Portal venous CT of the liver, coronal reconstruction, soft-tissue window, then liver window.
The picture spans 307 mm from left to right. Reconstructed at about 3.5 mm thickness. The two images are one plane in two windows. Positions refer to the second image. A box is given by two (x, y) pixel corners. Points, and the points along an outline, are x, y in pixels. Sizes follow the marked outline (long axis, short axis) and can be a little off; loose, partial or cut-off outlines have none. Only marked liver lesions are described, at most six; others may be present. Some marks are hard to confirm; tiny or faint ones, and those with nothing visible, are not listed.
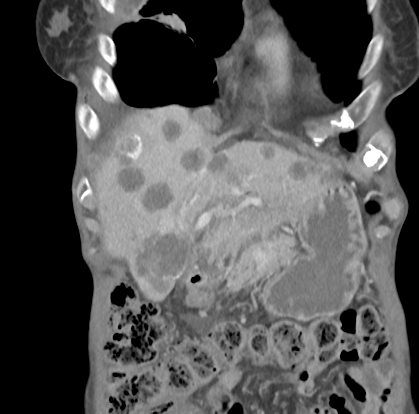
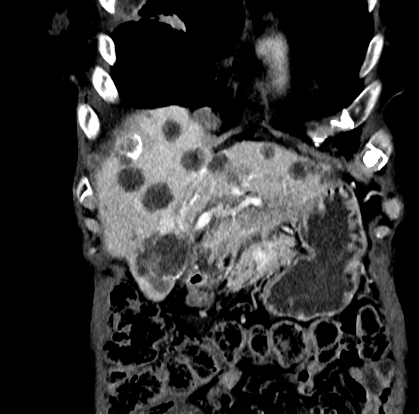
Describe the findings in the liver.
Seven focal liver lesions are marked on this plane. (1) 47 x 41 mm hypoattenuating, poorly enhancing mass in the liver, outline (155, 233) (157, 235) (173, 235) (178, 236) (179, 238) (189, 239) (194, 246) (194, 254) (189, 267) (184, 269) (177, 275) (171, 277) (169, 288) (164, 293) (159, 293) (158, 291) (153, 290) (145, 277) (138, 275) (135, 269) (136, 248) (142, 240) (154, 235). (2) Hypoattenuating lesion, mainly in the right lobe, at (158, 196). (3) Hypoattenuating focal lesion in the left lobe, 29 x 15 mm overall, outline (222, 153) (225, 154) (234, 167) (240, 168) (245, 172) (244, 178) (240, 182) (229, 182) (223, 172) (214, 172) (209, 170) (208, 162) (211, 158) (216, 156) (217, 154). (4) 18 x 16 mm round hypoattenuating, poorly enhancing focal lesion in the liver, outline (195, 149) (198, 149) (203, 153) (205, 158) (204, 164) (199, 170) (186, 170) (182, 166) (181, 158) (184, 153) (188, 152) (189, 150). (5) Oval poorly enhancing, hypoattenuating lesion, 22 x 14 mm, in the left hepatic lobe, outline (296, 161) (315, 165) (318, 168) (318, 171) (309, 172) (303, 179) (295, 179) (290, 175) (289, 168) (293, 162). (6) Hypoattenuating, poorly enhancing focal lesion, 16 x 14 mm, in the liver, outline (167, 120) (173, 120) (174, 122) (179, 124) (180, 133) (179, 136) (174, 140) (167, 140) (164, 136) (162, 127).
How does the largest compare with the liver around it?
Lesion 1 measures about 50 HU against about 95 HU in the liver around it.